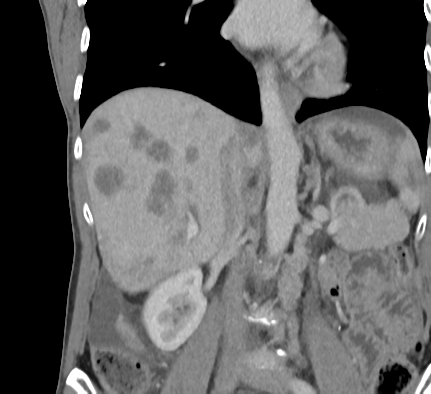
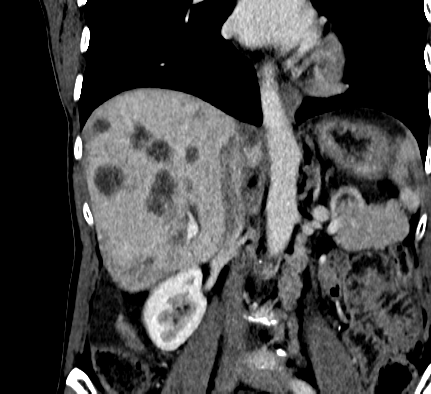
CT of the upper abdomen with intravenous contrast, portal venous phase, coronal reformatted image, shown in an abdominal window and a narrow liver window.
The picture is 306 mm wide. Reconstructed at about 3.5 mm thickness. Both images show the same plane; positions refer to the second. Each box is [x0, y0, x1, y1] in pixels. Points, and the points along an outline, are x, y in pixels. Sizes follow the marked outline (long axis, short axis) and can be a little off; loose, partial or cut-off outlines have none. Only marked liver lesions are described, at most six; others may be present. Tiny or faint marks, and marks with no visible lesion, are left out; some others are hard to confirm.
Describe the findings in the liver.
This plane shows six marked areas, which belong to three liver lesions. (1a) 34 by 19 mm oval poorly enhancing, hypoattenuating part in the right hepatic lobe, outline 161,169 164,169 169,173 176,182 177,188 168,211 164,215 156,215 155,213 148,211 147,197 156,173. (1b) 35 by 17 mm hypoattenuating, poorly enhancing part in the right hepatic lobe, outline 137,124 146,128 157,140 163,140 167,142 171,150 171,156 166,163 158,163 148,156 144,150 134,149 131,146 129,134 132,128. (1c) Rounded poorly enhancing, hypoattenuating part, 24 by 23 mm, in the right hepatic lobe, outline 106,164 118,166 122,169 125,176 125,187 112,195 101,194 94,184 94,175 96,169 98,166. (2) Poorly enhancing, hypoattenuating lesion, in the liver, at (249, 137). This plane passes near its edge. (1d) 14 by 11 mm hypoattenuating, poorly enhancing part in the right lobe, outline 96,118 105,118 110,124 109,129 100,133 93,132 91,126. (3) 10 by 9 mm round poorly enhancing, hypoattenuating lesion in the right hepatic lobe, outline 189,148 194,148 197,152 197,157 194,161 188,161 186,158 186,151.
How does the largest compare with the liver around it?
Part 1a's attenuation is about 50 HU; the adjacent liver is about 90 HU.